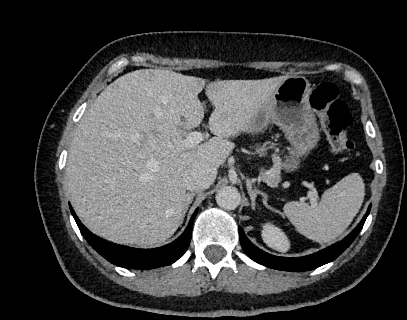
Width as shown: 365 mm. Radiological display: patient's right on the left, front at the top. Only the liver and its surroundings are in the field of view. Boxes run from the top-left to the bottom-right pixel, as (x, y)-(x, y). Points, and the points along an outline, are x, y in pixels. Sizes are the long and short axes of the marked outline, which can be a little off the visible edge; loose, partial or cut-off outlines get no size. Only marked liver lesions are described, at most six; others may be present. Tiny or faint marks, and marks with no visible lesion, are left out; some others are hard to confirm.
CT of the liver, portal venous phase, transverse slice, soft-tissue window.
Description: At least two marked liver lesions are seen on this slice. (1) Hypoattenuating focal lesion, 6 mm, in the liver, within (151, 130)-(157, 136). (2) 6 mm hypoattenuating lesion in the left hepatic lobe, within (180, 116)-(185, 121). At this size, lesion 2 is too small to characterize.
Impression: Multiple liver lesions, up to 6 mm here.